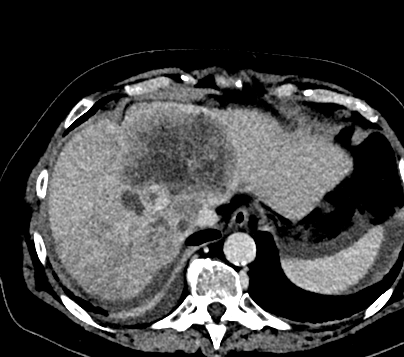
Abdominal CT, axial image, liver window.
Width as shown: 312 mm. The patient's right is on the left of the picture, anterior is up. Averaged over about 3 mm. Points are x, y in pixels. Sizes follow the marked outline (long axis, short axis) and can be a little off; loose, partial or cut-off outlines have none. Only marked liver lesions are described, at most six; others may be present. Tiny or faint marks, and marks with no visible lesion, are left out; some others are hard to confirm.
FINDINGS: A large lobulated hypoattenuating mass lesion is seen in the liver. Its attenuation is about 50 HU; the adjacent liver is about 85 HU. Its attenuation is heterogeneous, from about 25 to 80 HU. It could be a cluster of lesions or two adjacent lesions that have merged. It lies at (171, 155).
Impression: Large lobulated hypoattenuating mass lesion in the liver on this slice.